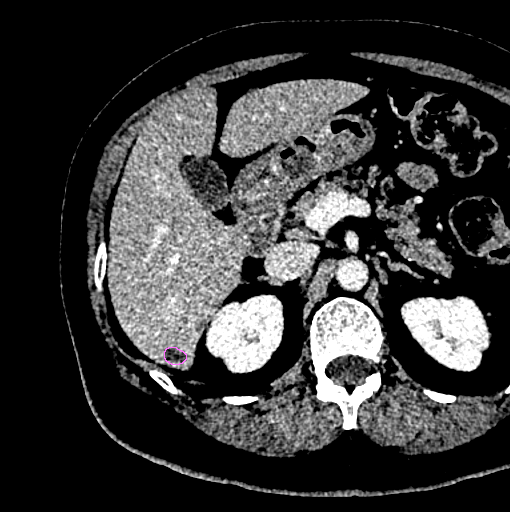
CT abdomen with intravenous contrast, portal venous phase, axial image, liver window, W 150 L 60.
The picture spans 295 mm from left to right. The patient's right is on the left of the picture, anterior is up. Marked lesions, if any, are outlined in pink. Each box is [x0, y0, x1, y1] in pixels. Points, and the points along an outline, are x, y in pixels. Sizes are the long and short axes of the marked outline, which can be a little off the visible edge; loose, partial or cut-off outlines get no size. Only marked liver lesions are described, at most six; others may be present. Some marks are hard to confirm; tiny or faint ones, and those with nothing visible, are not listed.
Description: There is an oval hypoattenuating lesion in the right liver lobe, measuring about 12 x 9 mm. Its attenuation is about 15 HU; the adjacent liver is about 80 HU. Its margin is well defined.
IMPRESSION: Oval hypoattenuating lesion, 1.2 cm, in the right liver lobe.